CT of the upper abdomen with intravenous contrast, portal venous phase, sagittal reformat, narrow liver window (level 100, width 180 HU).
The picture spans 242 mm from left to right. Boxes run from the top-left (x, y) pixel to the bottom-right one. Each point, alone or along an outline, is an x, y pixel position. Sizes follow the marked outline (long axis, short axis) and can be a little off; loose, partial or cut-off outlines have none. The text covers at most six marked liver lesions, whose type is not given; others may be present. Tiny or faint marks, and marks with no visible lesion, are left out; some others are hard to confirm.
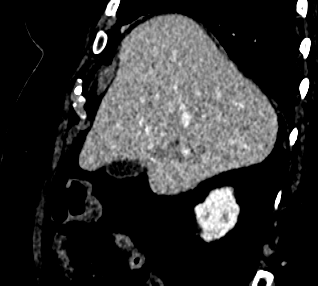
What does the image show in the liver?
There is a hypoattenuating focal lesion in the right liver lobe.
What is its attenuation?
Its attenuation is about 90 HU; the adjacent liver is about 115 HU.
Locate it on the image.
Position: (173, 152).